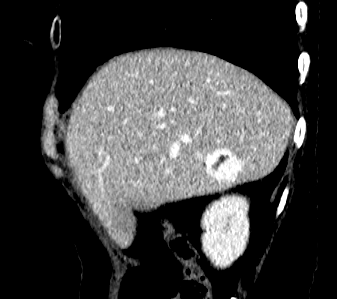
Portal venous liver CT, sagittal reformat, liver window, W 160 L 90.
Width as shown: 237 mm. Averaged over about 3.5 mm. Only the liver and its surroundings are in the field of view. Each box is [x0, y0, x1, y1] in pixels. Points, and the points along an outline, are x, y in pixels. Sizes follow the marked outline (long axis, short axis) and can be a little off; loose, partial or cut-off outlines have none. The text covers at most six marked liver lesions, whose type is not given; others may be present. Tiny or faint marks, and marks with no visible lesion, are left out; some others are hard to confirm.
Findings: There is a lesion with heterogeneous enhancement in the right liver lobe, posteriorly, measuring about 29 by 23 mm. Its edge follows 216,150 229,150 237,157 242,158 245,167 239,169 234,181 222,181 220,178 209,173 207,170 205,158 210,152.
Summary: Lesion with heterogeneous enhancement in the right liver lobe, up to 2.9 cm here.